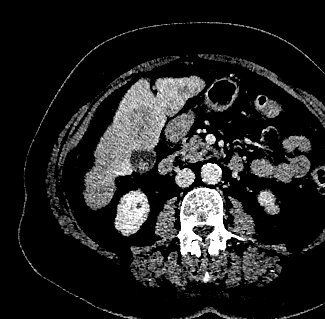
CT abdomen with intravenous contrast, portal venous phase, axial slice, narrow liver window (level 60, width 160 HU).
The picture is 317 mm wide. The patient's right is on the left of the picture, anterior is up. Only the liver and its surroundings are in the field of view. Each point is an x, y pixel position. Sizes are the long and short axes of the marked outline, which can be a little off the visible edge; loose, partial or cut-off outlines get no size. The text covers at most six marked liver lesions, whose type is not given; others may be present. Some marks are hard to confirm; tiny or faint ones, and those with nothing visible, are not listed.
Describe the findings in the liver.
This slice shows a faintly hypoattenuating lesion in the liver, about 40 x 26 mm.
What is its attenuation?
It is hypoattenuating to the liver parenchyma by about 15 HU (70 versus 85 HU).
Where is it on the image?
It lies at (143, 125).